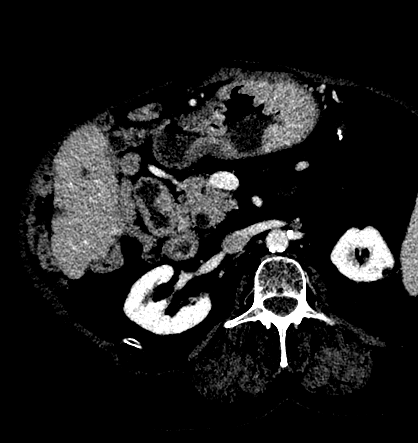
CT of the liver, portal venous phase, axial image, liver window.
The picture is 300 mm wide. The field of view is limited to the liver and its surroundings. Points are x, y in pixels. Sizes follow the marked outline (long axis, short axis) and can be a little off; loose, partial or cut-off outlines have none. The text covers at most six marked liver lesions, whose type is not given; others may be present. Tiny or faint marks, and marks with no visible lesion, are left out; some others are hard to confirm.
Description: This slice shows a hypoattenuating focal lesion in the right liver lobe, about 0.6 cm. It is too small to characterize. Location on the image: (85, 171).
Impression: Hypoattenuating focal lesion, 6 mm, in the right liver lobe.